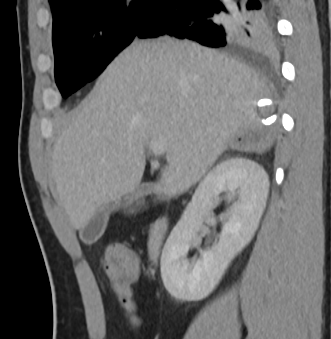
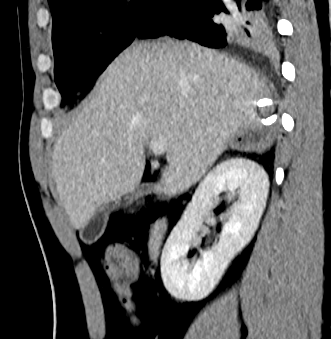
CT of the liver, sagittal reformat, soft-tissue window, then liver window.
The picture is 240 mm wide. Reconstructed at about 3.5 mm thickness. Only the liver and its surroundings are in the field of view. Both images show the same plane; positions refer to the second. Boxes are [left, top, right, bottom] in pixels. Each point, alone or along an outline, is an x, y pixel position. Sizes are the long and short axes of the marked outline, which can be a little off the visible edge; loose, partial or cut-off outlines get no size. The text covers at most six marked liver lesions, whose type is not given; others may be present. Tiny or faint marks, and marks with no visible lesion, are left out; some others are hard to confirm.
- Findings: There is a hypoattenuating mass in the right hepatic lobe, posteriorly, subcapsular, measuring about 31 x 19 mm.
- Appearance: Its attenuation is about 50 HU; the adjacent liver is about 85 HU.
- Position: It lies within [228, 124, 270, 151].
- Impression: Hypoattenuating mass, 3.1 cm, in the right hepatic lobe.